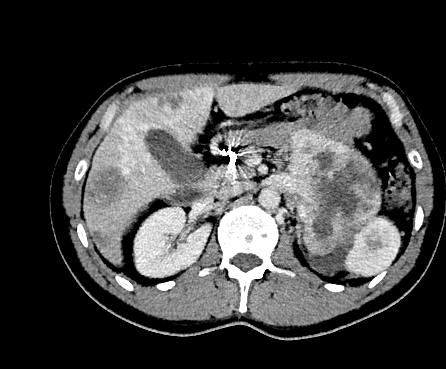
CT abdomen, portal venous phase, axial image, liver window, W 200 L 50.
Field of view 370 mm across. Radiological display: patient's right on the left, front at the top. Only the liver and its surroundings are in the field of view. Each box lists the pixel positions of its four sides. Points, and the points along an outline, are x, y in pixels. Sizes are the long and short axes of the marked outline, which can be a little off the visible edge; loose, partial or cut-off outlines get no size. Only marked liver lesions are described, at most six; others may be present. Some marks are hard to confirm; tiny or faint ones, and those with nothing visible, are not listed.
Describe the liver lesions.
Three marked liver lesions are seen on this slice. (1) Hypoattenuating mass lesion, 3.8 x 3.1 cm, in the right lobe, subcapsular, outline (99, 166) (112, 166) (117, 168) (124, 180) (123, 190) (119, 198) (115, 202) (105, 207) (96, 207) (92, 205) (89, 203) (86, 196) (87, 184) (89, 178) (92, 172). (2) Oval hypoattenuating, poorly enhancing lesion, 1.8 x 1.3 cm, in the liver, outline (171, 94) (177, 94) (181, 97) (181, 102) (178, 107) (172, 108) (160, 102) (162, 97). (3) 1.3 x 0.9 cm ovoid hypoattenuating focal lesion in the right lobe, outline (95, 232) (100, 232) (106, 236) (107, 240) (105, 244) (100, 244) (95, 240) (93, 235).
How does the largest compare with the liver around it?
Lesion 1 is hypoattenuating to the liver parenchyma by about 30 HU (55 versus 85 HU).